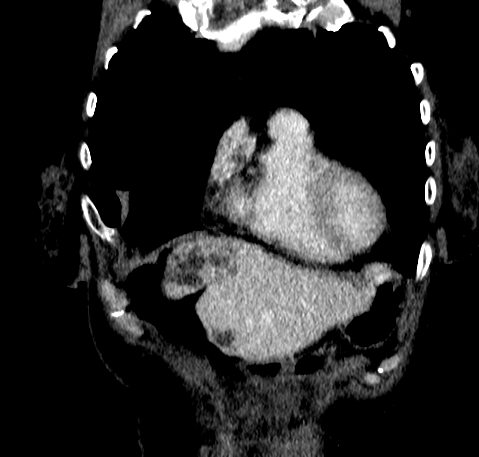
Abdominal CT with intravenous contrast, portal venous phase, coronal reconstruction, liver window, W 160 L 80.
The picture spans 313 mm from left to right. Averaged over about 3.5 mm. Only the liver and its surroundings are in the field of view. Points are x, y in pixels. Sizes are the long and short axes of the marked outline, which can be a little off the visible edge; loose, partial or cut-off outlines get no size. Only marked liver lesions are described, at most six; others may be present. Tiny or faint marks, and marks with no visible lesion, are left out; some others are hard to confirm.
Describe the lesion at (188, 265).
Hypoattenuating mass lesion in the liver, about 51 by 28 mm. Its attenuation is about 60 HU; the adjacent liver is about 100 HU. It is partially enhancing, ranging from about 30 to 95 HU.
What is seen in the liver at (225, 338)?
Hypoattenuating lesion in the liver, about 14 by 11 mm. It is hypoattenuating to the liver parenchyma by about 60 HU (40 versus 100 HU).